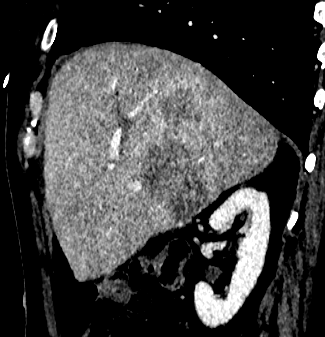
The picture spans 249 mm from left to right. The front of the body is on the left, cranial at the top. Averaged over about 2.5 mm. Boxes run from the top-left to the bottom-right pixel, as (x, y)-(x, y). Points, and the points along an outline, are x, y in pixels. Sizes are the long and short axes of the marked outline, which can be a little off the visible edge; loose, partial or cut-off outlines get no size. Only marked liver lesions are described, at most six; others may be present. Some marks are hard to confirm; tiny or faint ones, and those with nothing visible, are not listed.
Portal venous CT of the liver, sagittal reformat, liver window.
FINDINGS: Two focal liver lesions are marked on this plane. (1) Hypoattenuating mass lesion, 66 by 48 mm, in the right liver lobe, within (143, 137)-(206, 220). (2) 32 by 27 mm hypoattenuating mass lesion in the right hepatic lobe, within (161, 90)-(199, 123). Lesion 1's attenuation is about 65 HU; the adjacent liver is about 95 HU. It is partially enhancing, ranging from about 35 to 90 HU.
Impression: Multiple liver lesions in the right lobe, up to 6.6 cm here.